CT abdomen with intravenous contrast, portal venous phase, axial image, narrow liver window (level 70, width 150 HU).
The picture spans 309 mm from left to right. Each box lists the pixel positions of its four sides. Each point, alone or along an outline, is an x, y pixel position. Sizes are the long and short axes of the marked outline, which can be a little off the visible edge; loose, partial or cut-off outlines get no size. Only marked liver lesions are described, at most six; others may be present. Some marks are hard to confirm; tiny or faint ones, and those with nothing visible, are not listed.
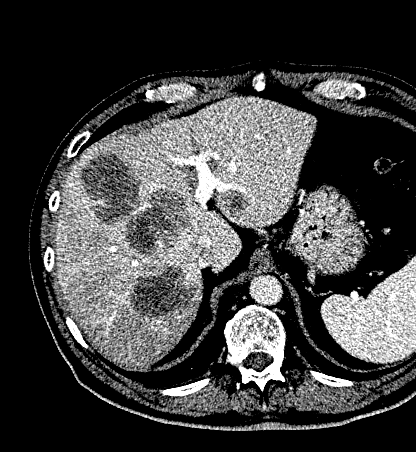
On this image: There are three marked areas on this slice; they are parts of two liver lesions. (1a) Poorly enhancing, hypoattenuating part mainly in the right lobe, 89 x 52 mm overall, outline (100, 153) (117, 156) (129, 168) (138, 183) (140, 208) (146, 206) (152, 193) (157, 190) (182, 196) (189, 223) (178, 231) (173, 241) (160, 244) (150, 254) (141, 254) (126, 241) (123, 220) (108, 224) (99, 220) (81, 178) (81, 171). (1b) Ovoid hypoattenuating, poorly enhancing part, 48 x 33 mm, in the right lobe, posteriorly, outline (167, 267) (175, 267) (181, 270) (183, 283) (187, 287) (194, 290) (192, 297) (186, 305) (167, 314) (159, 316) (142, 314) (135, 309) (131, 302) (131, 293) (136, 281) (139, 278) (153, 275). (2) 20 x 18 mm poorly enhancing, hypoattenuating lesion in the left hepatic lobe, outline (228, 190) (236, 190) (240, 192) (246, 200) (245, 207) (239, 213) (231, 214) (222, 203) (221, 197). Part 1a measures about 50 HU against about 95 HU in the liver around it. It may consist of adjoining lesions.
Summary: Multiple liver lesions in both lobes, up to 8.9 cm here. All are hypoattenuating to the liver.